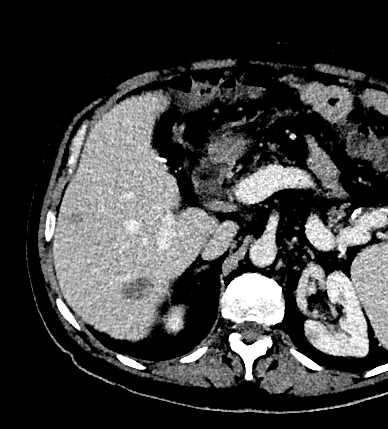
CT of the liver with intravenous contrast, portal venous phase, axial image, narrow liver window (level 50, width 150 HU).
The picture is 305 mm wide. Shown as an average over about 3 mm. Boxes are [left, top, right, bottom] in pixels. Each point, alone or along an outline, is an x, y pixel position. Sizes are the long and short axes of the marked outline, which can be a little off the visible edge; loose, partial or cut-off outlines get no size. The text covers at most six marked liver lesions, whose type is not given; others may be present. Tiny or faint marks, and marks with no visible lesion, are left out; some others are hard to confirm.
- Findings: Oval hypoattenuating, poorly enhancing focal lesion in the right hepatic lobe, posteriorly, about 2.4 x 1.6 cm.
- Appearance: Its attenuation is about 40 HU; the adjacent liver is about 75 HU.
- Position: It lies within [122, 277, 151, 299].
- Impression: Oval hypoattenuating, poorly enhancing focal lesion in the right hepatic lobe, 2.4 cm on this slice.